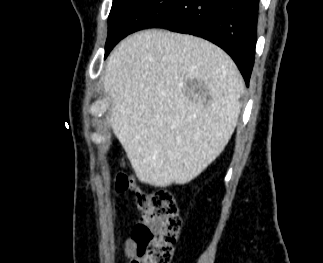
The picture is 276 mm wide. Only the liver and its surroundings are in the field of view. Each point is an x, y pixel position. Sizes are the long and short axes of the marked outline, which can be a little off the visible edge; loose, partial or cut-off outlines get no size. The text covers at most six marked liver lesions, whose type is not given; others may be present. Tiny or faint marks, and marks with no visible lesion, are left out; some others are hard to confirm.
Portal venous liver CT, sagittal reformat, soft-tissue window.
Two focal liver lesions are marked on this plane. (1) Oval hypoattenuating lesion, 29 by 22 mm, in the right liver lobe, at (197, 91). (2) Hypoattenuating lesion, in the right lobe, posteriorly, at (241, 99). This plane passes near its edge. Lesion 1 is hypoattenuating to the liver parenchyma by about 50 HU (90 versus 140 HU).